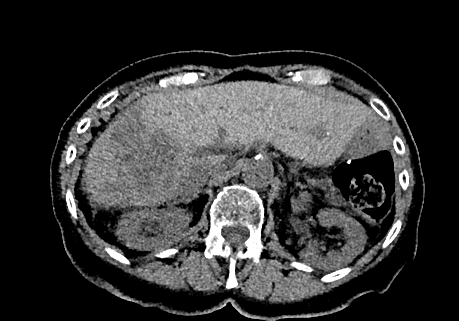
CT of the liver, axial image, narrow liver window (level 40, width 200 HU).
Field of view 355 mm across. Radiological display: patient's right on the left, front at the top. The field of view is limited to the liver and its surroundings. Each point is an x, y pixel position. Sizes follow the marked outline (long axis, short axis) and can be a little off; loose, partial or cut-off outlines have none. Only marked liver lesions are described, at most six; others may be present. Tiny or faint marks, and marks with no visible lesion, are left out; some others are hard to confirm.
FINDINGS: A large lesion is seen mainly in the right lobe. It could be a cluster of lesions or two adjacent lesions that have merged. It lies at (149, 159).
Impression: Large lesion mainly in the right lobe.